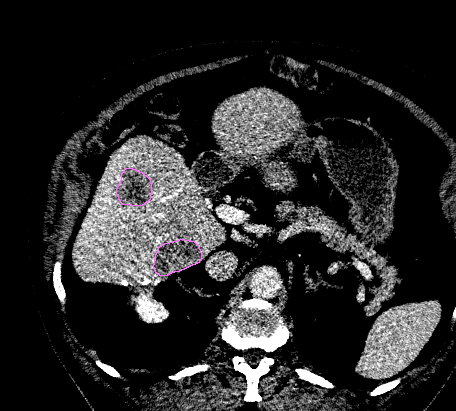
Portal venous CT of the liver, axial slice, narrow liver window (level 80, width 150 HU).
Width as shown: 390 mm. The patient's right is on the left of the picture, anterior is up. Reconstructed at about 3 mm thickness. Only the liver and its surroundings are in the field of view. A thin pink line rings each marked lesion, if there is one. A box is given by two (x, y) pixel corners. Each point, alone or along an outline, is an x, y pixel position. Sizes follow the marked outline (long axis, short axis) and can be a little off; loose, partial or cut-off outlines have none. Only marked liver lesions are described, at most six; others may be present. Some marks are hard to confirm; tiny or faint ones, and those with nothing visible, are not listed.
Description: Two focal liver lesions are marked on this slice. (1) Oval hypoattenuating, poorly enhancing mass lesion, 42 by 25 mm, mainly in the right lobe, subcapsular, at (175, 256). (2) Poorly enhancing, hypoattenuating mass, 33 by 30 mm, mostly in the right hepatic lobe, at (135, 188). Lesion 1 measures about 60 HU against about 90 HU in the liver around it.
Summary: Two liver lesions in the right lobe, the largest 4.2 cm on this slice.